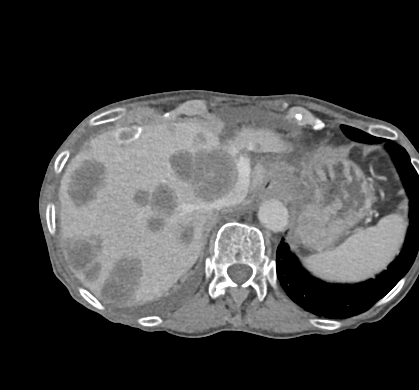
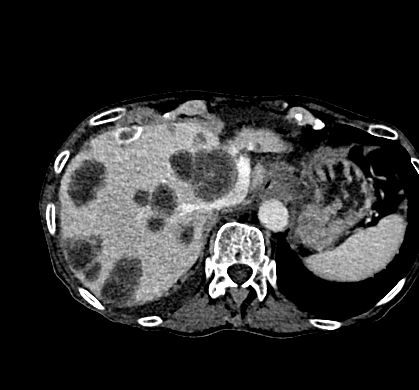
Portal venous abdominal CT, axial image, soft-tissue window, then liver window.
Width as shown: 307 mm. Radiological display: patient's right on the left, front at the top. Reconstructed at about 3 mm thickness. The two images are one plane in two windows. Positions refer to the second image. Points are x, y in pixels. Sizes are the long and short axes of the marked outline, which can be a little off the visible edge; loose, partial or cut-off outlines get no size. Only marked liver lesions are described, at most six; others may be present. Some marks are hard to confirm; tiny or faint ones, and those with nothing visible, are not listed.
Description: This slice shows six marked areas, which belong to three liver lesions. (1a) Poorly enhancing, hypoattenuating part in the right liver lobe, 66 x 40 mm overall, at (119, 285). (2) Poorly enhancing, hypoattenuating lesion, 51 x 40 mm, in the liver, at (211, 173). (1b) Oval hypoattenuating, poorly enhancing part, 37 x 25 mm, in the right liver lobe, at (85, 182). (1c) Lobulated hypoattenuating, poorly enhancing part, 37 x 32 mm overall, in the right lobe, at (162, 200). (1d) Round poorly enhancing, hypoattenuating part, 16 x 14 mm, in the right lobe, at (185, 232). (3) Hypoattenuating lesion in the right liver lobe, toward the front, at (126, 133). This slice passes near its upper end. Part 1a measures about 45 HU against about 100 HU in the liver around it. It may consist of adjoining lesions.
Impression: Multiple liver lesions, up to 6.6 cm here. All are hypoattenuating to the liver.